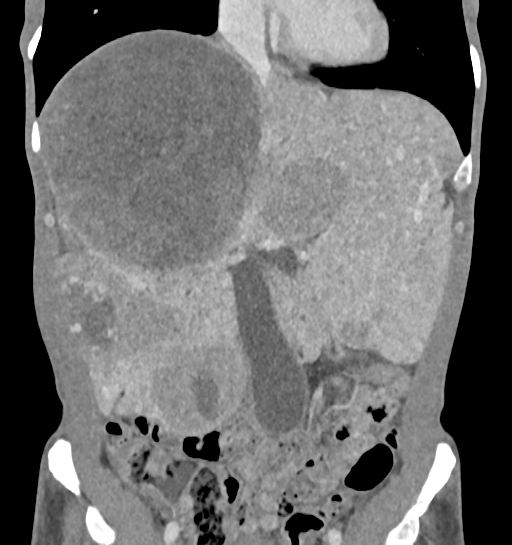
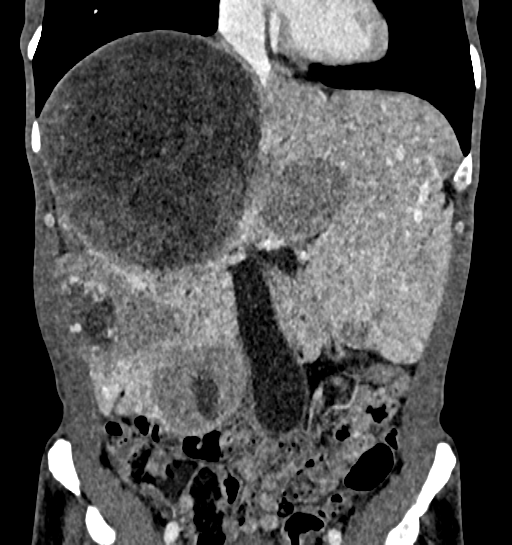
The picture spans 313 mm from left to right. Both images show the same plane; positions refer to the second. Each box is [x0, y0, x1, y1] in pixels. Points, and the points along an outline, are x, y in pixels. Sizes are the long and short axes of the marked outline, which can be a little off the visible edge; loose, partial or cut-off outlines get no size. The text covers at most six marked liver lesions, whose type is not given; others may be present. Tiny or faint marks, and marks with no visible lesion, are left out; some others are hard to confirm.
CT of the liver with intravenous contrast, portal venous phase, coronal reconstruction, soft-tissue window, then liver window.
This plane shows at least six marked areas, which belong to at least five liver lesions. (1) Large lobulated hypoattenuating mass, in the liver, subcapsular, at (156, 140). (2) Large hypoattenuating lesion, in the right hepatic lobe, at (101, 314). (3a) Hypoattenuating part, 63 by 53 mm, in the liver, outline 215,344 226,345 236,362 237,406 197,434 168,431 161,424 164,407 157,400 145,400 145,393 160,385 159,362. (4) Hypoattenuating focal lesion in the left lobe, at (360, 330). (3b) Hypoattenuating part, in the liver, at (201, 312). (5) Hypoattenuating focal lesion in the left lobe, at (420, 256). Lesion 1 measures about 40 HU against about 100 HU in the liver around it. It is partially enhancing, ranging from about 15 to 80 HU. Its outline is notched, as when neighboring lesions touch.